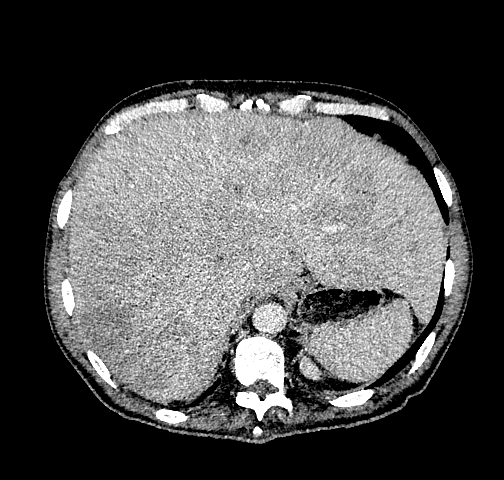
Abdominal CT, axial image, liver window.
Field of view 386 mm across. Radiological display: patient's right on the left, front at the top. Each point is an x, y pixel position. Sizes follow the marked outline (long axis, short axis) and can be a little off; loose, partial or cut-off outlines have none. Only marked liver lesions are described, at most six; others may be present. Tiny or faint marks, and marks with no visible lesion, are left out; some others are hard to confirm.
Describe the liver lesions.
At least four marked liver lesions are seen on this slice. (1) 5.2 x 4.1 cm slightly hypoattenuating lesion in the right hepatic lobe, toward the back, at (108, 328). (2) Lobulated mildly hypoattenuating lesion, in the left hepatic lobe, at (359, 185). (3) Slightly hypoattenuating lesion in the left hepatic lobe, at (256, 141). (4) 0.6 cm hypoattenuating lesion in the liver, at (219, 258).
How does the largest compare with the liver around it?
Lesion 1 measures about 45 HU against about 60 HU in the liver around it.